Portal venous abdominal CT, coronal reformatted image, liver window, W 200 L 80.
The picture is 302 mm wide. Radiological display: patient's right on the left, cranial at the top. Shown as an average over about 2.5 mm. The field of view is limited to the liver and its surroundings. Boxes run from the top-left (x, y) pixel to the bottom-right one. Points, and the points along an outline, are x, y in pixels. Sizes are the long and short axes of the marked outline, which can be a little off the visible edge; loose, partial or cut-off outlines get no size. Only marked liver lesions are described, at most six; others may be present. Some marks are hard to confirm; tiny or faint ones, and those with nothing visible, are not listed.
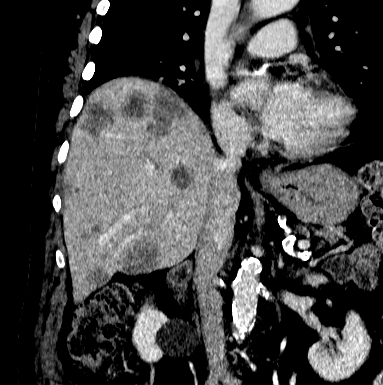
This plane shows at least seven marked liver lesions. (1) Poorly enhancing, hypoattenuating lesion, 8.8 x 3.7 cm overall, in the right hepatic lobe, subcapsular, within (80, 86) to (189, 136). (2) Round hypoattenuating, poorly enhancing mass in the right liver lobe, subcapsular, at (142, 256). This plane passes near its edge. (3) Round poorly enhancing, hypoattenuating lesion, 1.9 x 1.8 cm, in the liver, within (171, 165) to (192, 188). (4) 1.8 x 1.4 cm hypoattenuating, poorly enhancing lesion in the right liver lobe, within (86, 267) to (108, 284). (5) Hypoattenuating lesion, 0.7 x 0.5 cm, in the right lobe, within (92, 226) to (100, 232). (6) Hypoattenuating focal lesion, in the right liver lobe, at (85, 235). At this size, lesion 5 is too small to characterize. Lesion 1 measures about 60 HU against about 100 HU in the liver around it. It could be a cluster of lesions or two adjacent lesions that have merged.